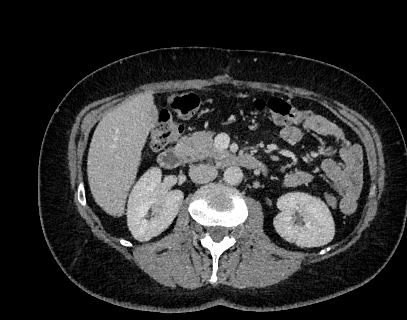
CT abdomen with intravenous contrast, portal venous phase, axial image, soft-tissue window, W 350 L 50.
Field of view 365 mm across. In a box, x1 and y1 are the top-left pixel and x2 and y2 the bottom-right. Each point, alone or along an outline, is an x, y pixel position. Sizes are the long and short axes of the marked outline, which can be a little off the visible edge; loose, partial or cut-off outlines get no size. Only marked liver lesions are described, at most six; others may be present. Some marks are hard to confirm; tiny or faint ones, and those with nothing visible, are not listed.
- Findings: This slice shows an ovoid hypoattenuating lesion in the liver, abutting the liver capsule, about 1.0 x 0.8 cm.
- Appearance: It is hypoattenuating to the liver parenchyma by about 25 HU (65 versus 90 HU).
- Position: It lies within x1=148 y1=108 x2=155 y2=118.
- Impression: Ovoid hypoattenuating lesion, 1.0 cm, in the liver.